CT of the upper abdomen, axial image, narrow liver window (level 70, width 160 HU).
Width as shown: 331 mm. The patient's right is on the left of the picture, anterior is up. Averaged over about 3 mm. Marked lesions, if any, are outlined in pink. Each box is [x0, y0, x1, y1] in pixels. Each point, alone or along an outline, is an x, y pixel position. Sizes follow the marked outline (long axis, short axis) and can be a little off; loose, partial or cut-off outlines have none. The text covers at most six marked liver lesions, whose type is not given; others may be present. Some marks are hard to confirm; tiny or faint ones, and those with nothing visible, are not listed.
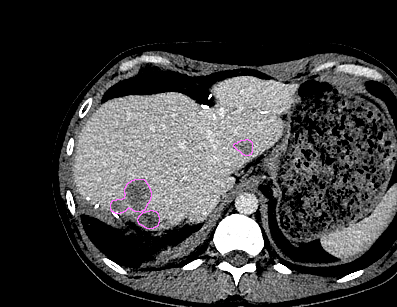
There are three marked areas on this slice; they are parts of two liver lesions. (1a) Hypoattenuating part in the right lobe, toward the back, 36 x 23 mm overall, at (138, 194). (1b) Hypoattenuating part, 17 x 14 mm, in the right hepatic lobe, toward the back, at (150, 219). (2) Hypoattenuating lesion, 15 x 12 mm, in the liver, at (245, 147). Part 1a measures about 60 HU against about 90 HU in the liver around it. It could be a cluster of lesions or two adjacent lesions that have merged.